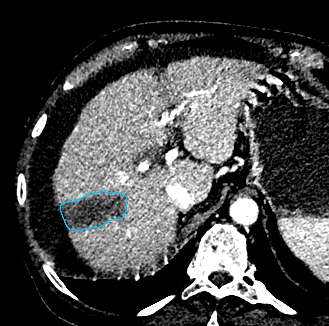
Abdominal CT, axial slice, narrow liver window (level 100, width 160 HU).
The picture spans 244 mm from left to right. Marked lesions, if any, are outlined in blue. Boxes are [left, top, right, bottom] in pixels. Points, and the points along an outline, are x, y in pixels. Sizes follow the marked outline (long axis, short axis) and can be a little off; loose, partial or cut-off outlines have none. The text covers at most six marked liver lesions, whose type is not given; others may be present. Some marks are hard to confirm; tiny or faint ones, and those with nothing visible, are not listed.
FINDINGS: Hypoattenuating lesion in the right lobe, about 49 by 24 mm. It is hypoattenuating to the liver parenchyma by about 55 HU (65 versus 120 HU).
IMPRESSION: Hypoattenuating lesion in the right lobe, 4.9 cm on this slice.